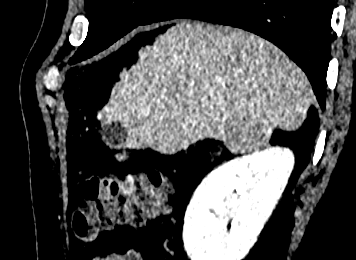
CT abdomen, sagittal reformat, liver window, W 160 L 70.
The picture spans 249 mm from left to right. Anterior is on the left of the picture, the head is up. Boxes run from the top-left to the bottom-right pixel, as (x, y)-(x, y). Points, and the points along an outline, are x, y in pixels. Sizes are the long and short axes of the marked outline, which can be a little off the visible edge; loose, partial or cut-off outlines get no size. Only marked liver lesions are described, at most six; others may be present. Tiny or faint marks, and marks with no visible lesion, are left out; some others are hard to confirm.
On this image: Two focal liver lesions are marked on this plane. (1) Mildly hypoattenuating mass in the right lobe, posteriorly, subcapsular, at (251, 136). (2) 19 x 18 mm rounded hypoattenuating lesion in the right lobe, anteriorly, subcapsular, within (102, 122)-(126, 145). Lesion 1 is hypoattenuating to the liver parenchyma by about 15 HU (80 versus 95 HU).
Impression: Multiple liver lesions in the right lobe.